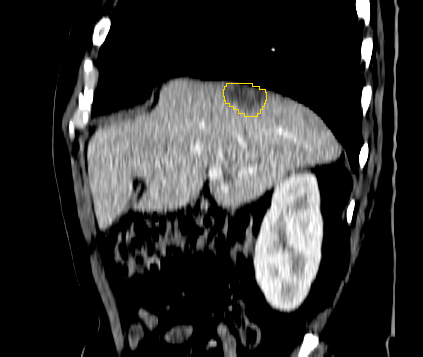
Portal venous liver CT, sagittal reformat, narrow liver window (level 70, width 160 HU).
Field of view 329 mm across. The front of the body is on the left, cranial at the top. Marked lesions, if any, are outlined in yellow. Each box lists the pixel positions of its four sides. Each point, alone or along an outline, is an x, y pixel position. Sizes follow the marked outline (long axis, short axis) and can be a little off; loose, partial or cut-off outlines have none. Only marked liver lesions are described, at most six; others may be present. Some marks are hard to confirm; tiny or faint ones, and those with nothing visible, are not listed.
On this image: An ovoid poorly enhancing, hypoattenuating lesion is seen in the right liver lobe, subcapsular; it measures about 33 by 25 mm on this plane. It is hypoattenuating to the liver parenchyma by about 45 HU (45 versus 90 HU).
IMPRESSION: Ovoid poorly enhancing, hypoattenuating lesion, 3.3 cm, in the right liver lobe.